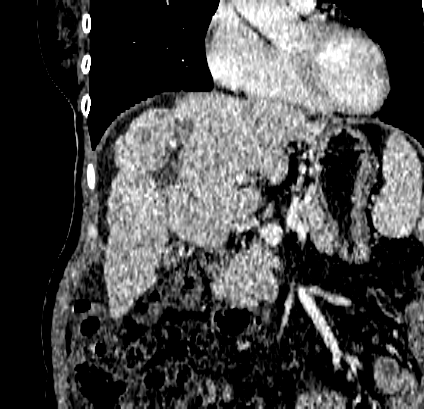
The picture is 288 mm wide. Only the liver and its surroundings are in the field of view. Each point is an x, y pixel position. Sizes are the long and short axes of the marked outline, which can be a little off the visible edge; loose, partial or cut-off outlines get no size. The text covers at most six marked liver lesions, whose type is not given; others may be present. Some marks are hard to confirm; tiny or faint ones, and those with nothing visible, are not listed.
Abdominal CT with intravenous contrast, portal venous phase, coronal reformatted image, liver window, W 150 L 70.
Description: Mildly hypoattenuating lesion mostly in the right hepatic lobe. Its attenuation is about 80 HU; the adjacent liver is about 95 HU. It enhances only in part, measuring from about 30 to 110 HU. It lies at (158, 147).
IMPRESSION: Mildly hypoattenuating lesion mostly in the right hepatic lobe.